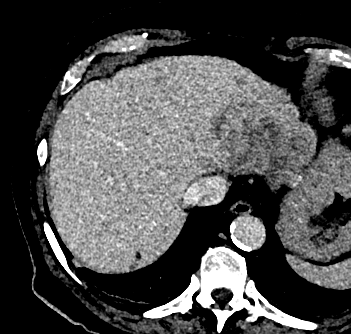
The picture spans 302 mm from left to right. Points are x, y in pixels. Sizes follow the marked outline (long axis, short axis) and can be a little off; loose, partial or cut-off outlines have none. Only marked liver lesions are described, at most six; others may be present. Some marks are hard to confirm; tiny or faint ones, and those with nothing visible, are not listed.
CT of the liver, transverse slice, narrow liver window (level 90, width 160 HU).
- Findings: This slice shows four marked liver lesions. (1) 8.7 x 6.3 cm hypoattenuating lesion in the left hepatic lobe, at (251, 140). (2) 1.1 x 1.0 cm round hypoattenuating lesion in the left hepatic lobe, at (240, 80). (3) Hypoattenuating focal lesion in the left liver lobe, at (159, 79). It is larger on the slices below. (4) Hypoattenuating focal lesion, 0.7 x 0.5 cm, in the right hepatic lobe, posteriorly, at (138, 255). At this size, lesion 4 is too small to characterize.
- Appearance: Lesion 1's attenuation is about 75 HU; the adjacent liver is about 100 HU.
- Impression: Multiple liver lesions in both lobes, up to 8.7 cm here. All are hypoattenuating to the liver.